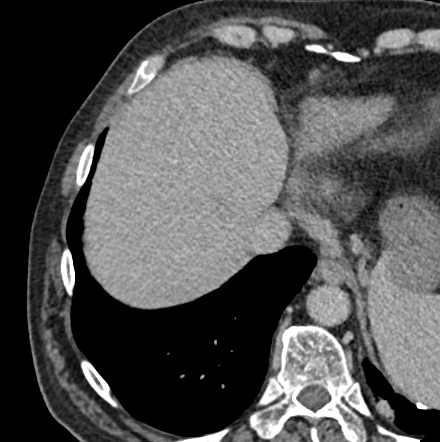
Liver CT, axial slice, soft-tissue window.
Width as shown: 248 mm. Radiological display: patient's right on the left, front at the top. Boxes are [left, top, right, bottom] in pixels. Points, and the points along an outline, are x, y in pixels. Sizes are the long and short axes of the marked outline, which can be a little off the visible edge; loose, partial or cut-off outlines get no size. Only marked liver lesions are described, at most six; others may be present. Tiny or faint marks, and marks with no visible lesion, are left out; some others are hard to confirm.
- Findings: This slice shows a hypoattenuating lesion in the liver. It is larger on the slices below.
- Appearance: It measures about 70 HU against about 95 HU in the liver around it.
- Position: It lies at (221, 205).
- Impression: Hypoattenuating lesion in the liver.